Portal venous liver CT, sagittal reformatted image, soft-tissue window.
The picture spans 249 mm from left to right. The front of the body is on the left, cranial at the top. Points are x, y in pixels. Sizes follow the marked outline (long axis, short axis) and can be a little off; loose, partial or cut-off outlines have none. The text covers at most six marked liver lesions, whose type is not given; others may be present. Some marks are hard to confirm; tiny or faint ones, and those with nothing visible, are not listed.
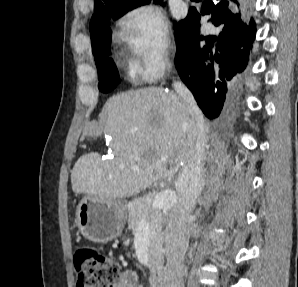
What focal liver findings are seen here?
Two marked liver lesions are seen on this plane. (1) Hypoattenuating lesion, 1.9 x 1.6 cm, in the liver, at (155, 119). (2) 1.4 x 1.3 cm round poorly enhancing, hypoattenuating lesion in the liver, at (150, 154).
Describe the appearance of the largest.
Lesion 1's attenuation is about 60 HU; the adjacent liver is about 95 HU.